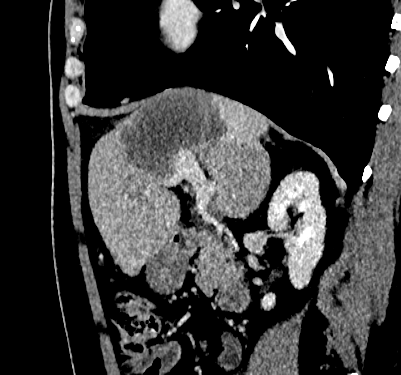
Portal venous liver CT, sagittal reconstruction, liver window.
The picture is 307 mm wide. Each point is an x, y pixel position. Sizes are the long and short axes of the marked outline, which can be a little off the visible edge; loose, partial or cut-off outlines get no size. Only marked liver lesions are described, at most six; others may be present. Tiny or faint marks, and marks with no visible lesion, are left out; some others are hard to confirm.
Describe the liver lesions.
Poorly enhancing, hypoattenuating lesion in the liver, subcapsular, about 81 by 62 mm.
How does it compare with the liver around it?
It is hypoattenuating to the liver parenchyma by about 50 HU (40 versus 90 HU).